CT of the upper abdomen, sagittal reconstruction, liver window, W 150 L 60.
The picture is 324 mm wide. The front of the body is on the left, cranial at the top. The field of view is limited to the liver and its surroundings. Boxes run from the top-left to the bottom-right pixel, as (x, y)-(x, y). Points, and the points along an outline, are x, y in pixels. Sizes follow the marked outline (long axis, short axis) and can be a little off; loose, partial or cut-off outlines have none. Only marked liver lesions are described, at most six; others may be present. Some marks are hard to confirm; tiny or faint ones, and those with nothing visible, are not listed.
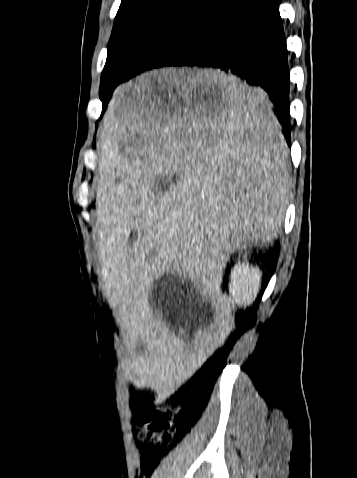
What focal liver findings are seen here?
This plane shows five marked areas, which belong to four liver lesions. (1a) Large slightly hypoattenuating part, in the right hepatic lobe, at (173, 118). (2) Hypoattenuating mass, 67 x 53 mm, in the right lobe, outline (167, 271) (191, 277) (192, 280) (201, 284) (202, 292) (212, 299) (214, 306) (213, 321) (209, 327) (197, 332) (192, 340) (184, 340) (169, 332) (166, 327) (160, 325) (158, 317) (152, 312) (149, 303) (152, 286) (155, 280). (1b) Hypoattenuating part in the right liver lobe, at (164, 179). (3) Hypoattenuating lesion in the right lobe, at (140, 348). This plane passes near its edge. (4) Hypoattenuating lesion in the right lobe, toward the front, at (117, 180).
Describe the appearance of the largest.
Part 1a is hypoattenuating to the liver parenchyma by about 15 HU (60 versus 75 HU).